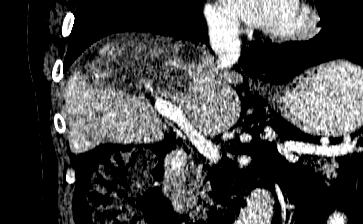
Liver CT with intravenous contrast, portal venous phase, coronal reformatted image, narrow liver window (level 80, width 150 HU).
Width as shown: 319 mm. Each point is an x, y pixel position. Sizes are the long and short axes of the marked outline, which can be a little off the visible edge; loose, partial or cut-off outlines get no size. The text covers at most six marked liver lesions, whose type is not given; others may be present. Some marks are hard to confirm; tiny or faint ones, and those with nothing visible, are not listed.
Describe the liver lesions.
There is a lobulated hypoattenuating, poorly enhancing mass mostly in the right hepatic lobe, subcapsular, measuring about 112 x 55 mm overall.
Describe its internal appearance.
It is hypoattenuating to the liver parenchyma by about 45 HU (45 versus 90 HU). It could be a cluster of lesions or two adjacent lesions that have merged.